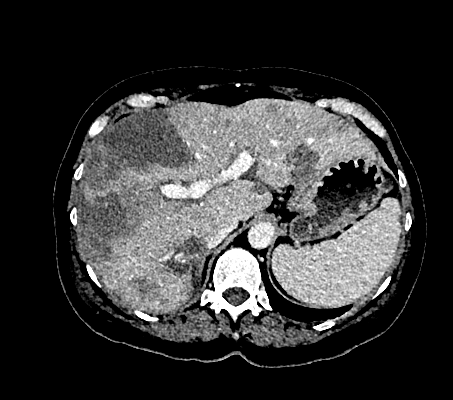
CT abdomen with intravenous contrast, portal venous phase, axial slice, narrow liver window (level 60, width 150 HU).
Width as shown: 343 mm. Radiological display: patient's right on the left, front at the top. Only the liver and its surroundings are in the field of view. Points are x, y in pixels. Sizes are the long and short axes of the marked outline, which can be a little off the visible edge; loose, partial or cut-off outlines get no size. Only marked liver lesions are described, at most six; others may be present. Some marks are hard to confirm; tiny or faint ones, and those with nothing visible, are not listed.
FINDINGS: This slice shows at least six marked areas, which belong to at least four liver lesions. (1a) Hypoattenuating, poorly enhancing part, 82 x 46 mm, in the liver, at (148, 139). (1b) Large hypoattenuating part, in the right hepatic lobe, at (113, 217). (1c) 35 x 24 mm hypoattenuating part in the liver, at (181, 259). (2) 30 x 23 mm ovoid poorly enhancing, hypoattenuating mass in the left lobe, at (303, 160). (3) Hypoattenuating lesion in the right hepatic lobe, posteriorly, at (142, 285). (4) Round poorly enhancing, hypoattenuating focal lesion, 11 x 10 mm, in the liver, at (259, 187). Part 1a is hypoattenuating to the liver parenchyma by about 35 HU (40 versus 75 HU).
IMPRESSION: Multiple liver lesions in both lobes. All are hypoattenuating to the liver.